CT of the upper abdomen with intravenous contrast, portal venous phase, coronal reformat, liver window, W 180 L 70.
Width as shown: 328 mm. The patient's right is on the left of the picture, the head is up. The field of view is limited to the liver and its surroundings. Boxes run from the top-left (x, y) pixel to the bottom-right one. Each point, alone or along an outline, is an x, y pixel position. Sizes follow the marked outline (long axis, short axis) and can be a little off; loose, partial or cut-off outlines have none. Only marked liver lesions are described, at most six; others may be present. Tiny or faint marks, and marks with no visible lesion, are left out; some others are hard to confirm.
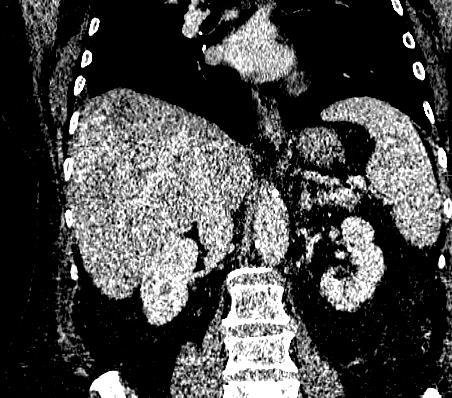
Two focal liver lesions are marked on this plane. (1) Hypoattenuating lesion in the right liver lobe, at (104, 187). (2) 27 x 20 mm oval hypoattenuating lesion in the right lobe, within (104, 100) to (140, 127). Lesion 1's attenuation is about 65 HU; the adjacent liver is about 95 HU. It is partially enhancing, ranging from about 25 to 115 HU.